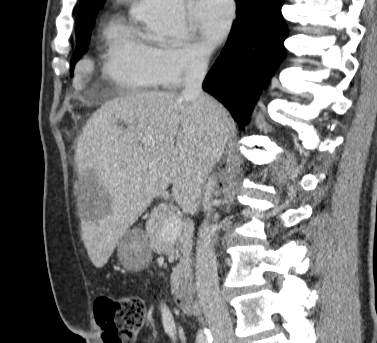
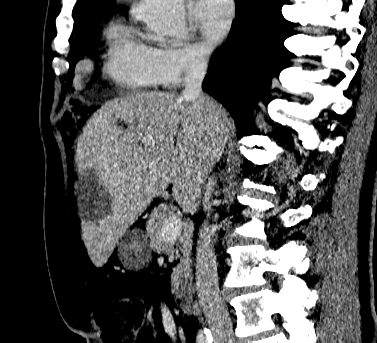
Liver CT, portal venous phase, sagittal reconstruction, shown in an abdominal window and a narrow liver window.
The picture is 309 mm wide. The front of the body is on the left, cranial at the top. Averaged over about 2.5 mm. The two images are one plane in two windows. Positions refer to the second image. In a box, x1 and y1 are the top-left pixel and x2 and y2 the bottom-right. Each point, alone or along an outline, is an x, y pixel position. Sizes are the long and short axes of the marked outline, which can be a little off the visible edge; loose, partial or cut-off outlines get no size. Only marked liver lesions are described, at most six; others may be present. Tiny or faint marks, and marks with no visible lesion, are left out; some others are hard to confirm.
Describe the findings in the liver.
Two marked liver lesions are seen on this plane. (1) Hypoattenuating, poorly enhancing mass, in the left hepatic lobe, subcapsular, at (93, 202). Only its margin lies in this plane. (2) 10 x 7 mm hypoattenuating lesion in the left hepatic lobe, within x1=116 y1=119 x2=127 y2=128.
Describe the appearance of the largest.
Lesion 1 is hypoattenuating to the liver parenchyma by about 55 HU (50 versus 105 HU). It is well circumscribed.